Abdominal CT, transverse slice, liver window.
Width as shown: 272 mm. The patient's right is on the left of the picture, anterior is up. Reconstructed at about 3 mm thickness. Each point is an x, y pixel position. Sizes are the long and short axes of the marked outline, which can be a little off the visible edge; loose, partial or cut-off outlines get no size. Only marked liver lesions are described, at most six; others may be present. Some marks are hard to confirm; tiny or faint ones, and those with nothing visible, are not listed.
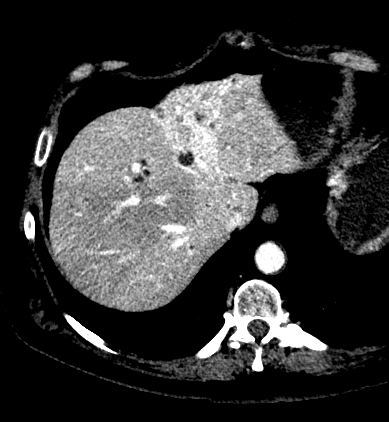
There is a rounded hypoattenuating lesion in the liver, measuring about 11 by 10 mm. It is hypoattenuating to the liver parenchyma by about 100 HU (35 versus 135 HU). Its margin is well defined. Location on the image: (186, 158).